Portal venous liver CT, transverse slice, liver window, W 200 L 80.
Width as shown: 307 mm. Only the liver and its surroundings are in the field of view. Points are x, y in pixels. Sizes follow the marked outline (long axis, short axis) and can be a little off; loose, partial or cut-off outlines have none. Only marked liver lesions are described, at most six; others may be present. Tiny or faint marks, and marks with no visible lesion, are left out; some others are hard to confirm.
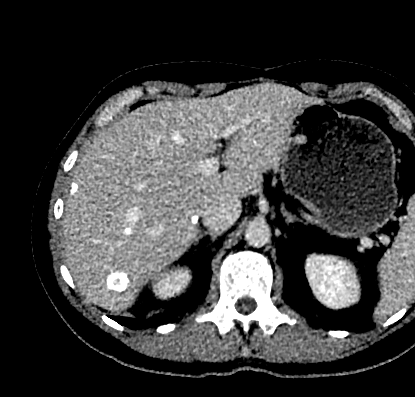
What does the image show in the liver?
This slice shows a markedly hyperattenuating lesion in the right lobe, posteriorly, about 15 x 14 mm.
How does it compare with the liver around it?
A markedly hyperattenuating focus of over 300 HU lies within it.